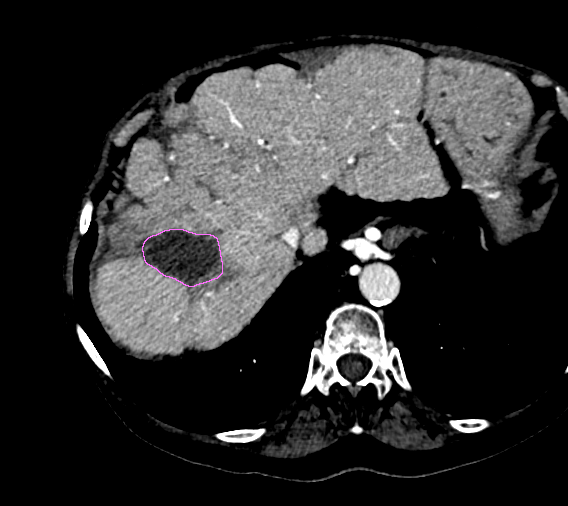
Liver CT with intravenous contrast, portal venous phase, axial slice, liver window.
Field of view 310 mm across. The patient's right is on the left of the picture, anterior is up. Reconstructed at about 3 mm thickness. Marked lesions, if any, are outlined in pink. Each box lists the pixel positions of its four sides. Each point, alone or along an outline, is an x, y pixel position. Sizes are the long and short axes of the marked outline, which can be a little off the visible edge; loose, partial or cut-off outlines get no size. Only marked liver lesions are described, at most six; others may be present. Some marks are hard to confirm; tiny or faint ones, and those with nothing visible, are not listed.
On this image: This slice shows an oval hypoattenuating mass in the right liver lobe, about 4.5 x 3.0 cm. It measures about 35 HU against about 115 HU in the liver around it. It is well defined.
Impression: Oval hypoattenuating mass in the right liver lobe, up to 4.5 cm here.